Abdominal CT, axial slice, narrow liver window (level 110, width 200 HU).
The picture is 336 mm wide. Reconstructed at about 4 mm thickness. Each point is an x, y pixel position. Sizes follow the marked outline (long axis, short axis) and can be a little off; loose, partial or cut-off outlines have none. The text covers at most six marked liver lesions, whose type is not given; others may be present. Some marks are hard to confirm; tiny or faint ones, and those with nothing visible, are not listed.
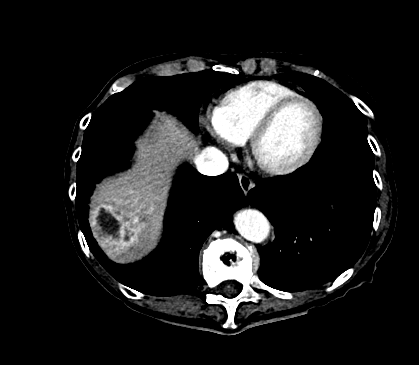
There is a hypoattenuating lesion in the right liver lobe. It is larger on the slices below. Its attenuation is about 40 HU; the adjacent liver is about 125 HU. It is heterogeneous, ranging from about 25 to 105 HU. Its margin is well defined. It lies at (108, 226).